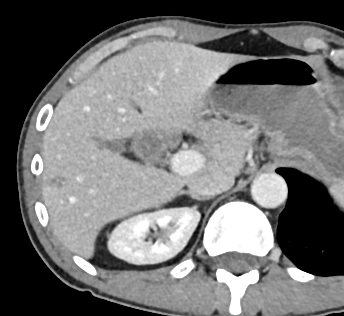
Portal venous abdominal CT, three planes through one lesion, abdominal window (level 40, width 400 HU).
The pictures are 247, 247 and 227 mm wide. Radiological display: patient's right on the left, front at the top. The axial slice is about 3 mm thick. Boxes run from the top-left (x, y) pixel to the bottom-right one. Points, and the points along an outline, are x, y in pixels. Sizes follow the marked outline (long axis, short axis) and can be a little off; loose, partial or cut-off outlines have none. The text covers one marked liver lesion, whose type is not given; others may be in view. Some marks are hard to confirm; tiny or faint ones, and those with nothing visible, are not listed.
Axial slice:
A hypoattenuating focal lesion is seen in the right hepatic lobe; it measures about 12 by 9 mm on this slice. It measures about 75 HU against about 115 HU in the liver around it. Location on the image: (48, 175) to (64, 187).
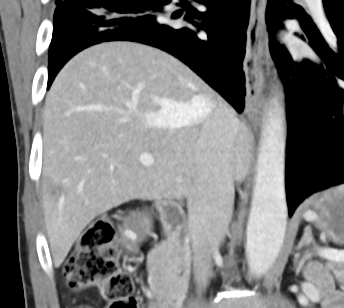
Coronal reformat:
Location on the image: (55, 191).
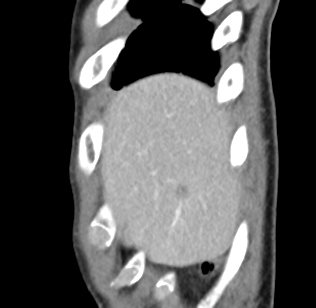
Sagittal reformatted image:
10 by 10 mm. Its bounding box is (175, 184) to (187, 197).
Summary: Hypoattenuating focal lesion in the right hepatic lobe.